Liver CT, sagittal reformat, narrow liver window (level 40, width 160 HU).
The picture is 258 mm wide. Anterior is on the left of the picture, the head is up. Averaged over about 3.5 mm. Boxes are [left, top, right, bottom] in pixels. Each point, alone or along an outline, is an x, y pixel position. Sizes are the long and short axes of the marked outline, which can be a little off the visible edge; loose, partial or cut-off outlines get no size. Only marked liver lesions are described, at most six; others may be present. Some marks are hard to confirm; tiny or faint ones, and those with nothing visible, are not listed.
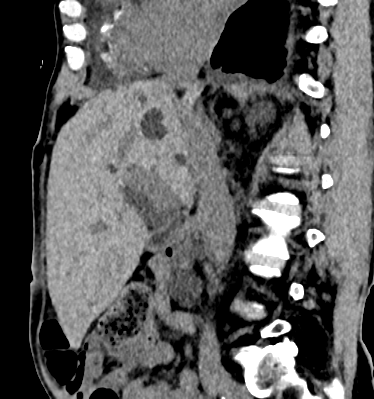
- Findings: At least two marked liver lesions are seen on this plane. (1) Oval hypoattenuating lesion, 23 by 17 mm, in the liver, outline 150,109 158,109 162,113 166,132 159,140 150,140 149,138 144,137 141,130 141,120 145,113. (2) Hypoattenuating focal lesion, 8 mm, in the liver, outline 178,154 183,155 185,158 183,164 177,163 175,160 175,157. At this size, lesion 2 is too small to characterize.
- Appearance: Lesion 1 is hypoattenuating to the liver parenchyma by about 45 HU (10 versus 55 HU).
- Impression: Multiple liver lesions, up to 2.3 cm here.